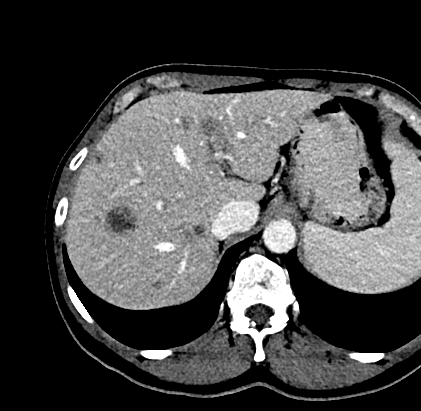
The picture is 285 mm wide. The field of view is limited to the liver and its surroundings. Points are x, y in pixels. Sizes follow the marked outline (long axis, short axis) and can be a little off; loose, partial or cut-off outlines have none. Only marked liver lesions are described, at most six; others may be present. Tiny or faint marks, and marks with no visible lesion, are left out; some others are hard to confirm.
Abdominal CT, portal venous phase, axial image, liver window.
Findings: At least three marked liver lesions are seen on this slice. (1) 2.0 x 1.8 cm poorly enhancing, hypoattenuating lesion in the right hepatic lobe, at (120, 220). (2) Hypoattenuating focal lesion, in the liver, at (208, 125). This slice passes near its lower end. (3) Hypoattenuating lesion, 0.5 cm, in the liver, at (198, 230). Lesion 3 is too small to characterize. Lesion 1 is hypoattenuating to the liver parenchyma by about 55 HU (50 versus 105 HU).
Impression: Multiple liver lesions, up to 2.0 cm here. All are hypoattenuating to the liver.